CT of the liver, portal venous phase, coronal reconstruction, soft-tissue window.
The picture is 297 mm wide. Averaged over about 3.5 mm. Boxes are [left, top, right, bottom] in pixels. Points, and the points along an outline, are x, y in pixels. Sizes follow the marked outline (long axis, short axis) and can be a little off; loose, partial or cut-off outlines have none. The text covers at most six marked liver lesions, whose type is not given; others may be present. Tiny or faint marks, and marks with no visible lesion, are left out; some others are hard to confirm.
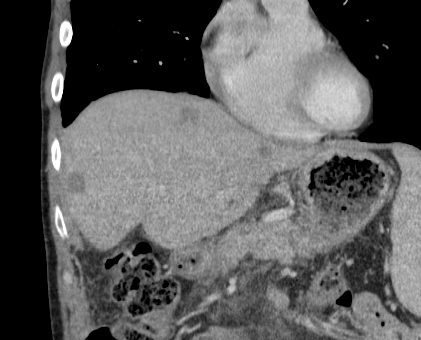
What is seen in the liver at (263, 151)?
Hypoattenuating focal lesion in the liver.
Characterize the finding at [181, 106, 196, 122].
Rounded hypoattenuating, poorly enhancing lesion in the liver, about 1.3 x 1.3 cm. It is hypoattenuating to the liver parenchyma by about 30 HU (55 versus 85 HU).
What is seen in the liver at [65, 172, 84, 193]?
Round hypoattenuating, poorly enhancing lesion in the liver, about 1.6 x 1.5 cm. It is hypoattenuating to the liver parenchyma by about 40 HU (50 versus 90 HU).